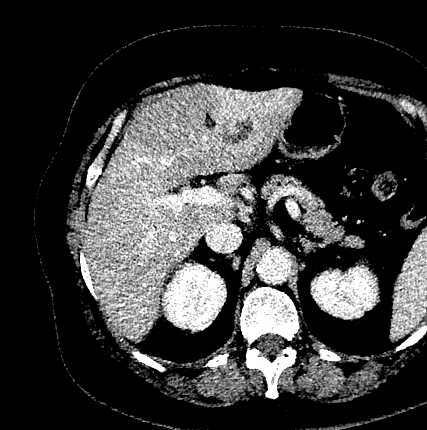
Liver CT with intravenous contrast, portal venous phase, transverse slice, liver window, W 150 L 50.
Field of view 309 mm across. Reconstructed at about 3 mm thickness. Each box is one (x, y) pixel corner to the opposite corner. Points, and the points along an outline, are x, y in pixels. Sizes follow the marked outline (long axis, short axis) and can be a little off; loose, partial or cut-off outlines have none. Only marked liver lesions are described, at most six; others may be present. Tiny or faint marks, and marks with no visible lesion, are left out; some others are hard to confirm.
Description: There is a hypoattenuating focal lesion in the left hepatic lobe, measuring about 24 x 18 mm. It measures about 45 HU against about 80 HU in the liver around it. It enhances only in part, measuring from about 15 to 90 HU. Its edge follows 241,119 247,119 251,123 251,132 247,138 234,143 224,141 222,137 223,125 230,121.
Impression: Hypoattenuating focal lesion, 2.4 cm, in the left hepatic lobe.